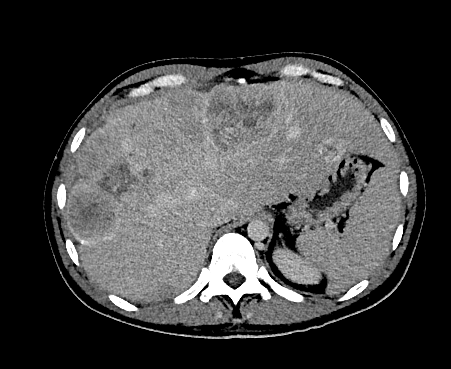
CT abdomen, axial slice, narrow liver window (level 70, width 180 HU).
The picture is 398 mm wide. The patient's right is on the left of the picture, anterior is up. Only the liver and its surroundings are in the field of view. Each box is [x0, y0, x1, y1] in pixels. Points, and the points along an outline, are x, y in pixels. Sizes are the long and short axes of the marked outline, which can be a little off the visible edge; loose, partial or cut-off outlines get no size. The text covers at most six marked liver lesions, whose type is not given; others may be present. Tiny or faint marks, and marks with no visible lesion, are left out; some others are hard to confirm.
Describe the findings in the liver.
This slice shows at least four marked liver lesions. (1) Large heterogeneous lesion, in the right liver lobe, at (104, 193). (2) Rounded slightly hypoattenuating lesion, 66 by 58 mm, in the left liver lobe, within [207, 88, 274, 149]. (3) Slightly hypoattenuating lesion, in the left liver lobe, at (330, 150). (4) 9 mm hypoattenuating lesion in the right liver lobe, within [142, 170, 151, 179]. Lesion 4 is too small to characterize.